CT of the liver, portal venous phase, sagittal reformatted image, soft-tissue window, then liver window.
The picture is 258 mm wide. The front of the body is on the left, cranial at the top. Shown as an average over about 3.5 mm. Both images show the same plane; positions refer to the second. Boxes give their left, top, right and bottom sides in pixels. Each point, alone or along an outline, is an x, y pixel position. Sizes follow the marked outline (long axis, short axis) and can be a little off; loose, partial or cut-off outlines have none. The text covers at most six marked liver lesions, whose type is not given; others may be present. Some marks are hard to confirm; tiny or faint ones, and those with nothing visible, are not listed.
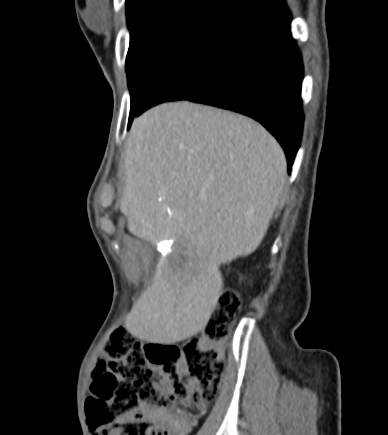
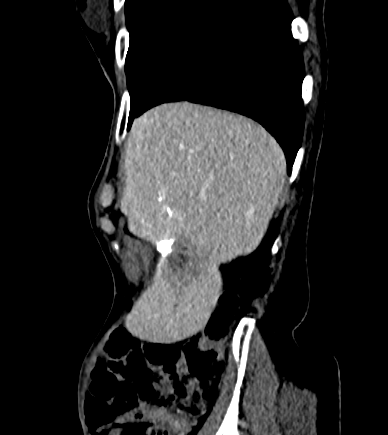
Description: This plane shows a hypoattenuating mass in the right lobe. Its attenuation is about 70 HU; the adjacent liver is about 95 HU. Its attenuation is heterogeneous, from about 50 to 110 HU. A markedly hyperattenuating focus of over 500 HU lies within it at (165, 246). Location on the image: (183, 264).
IMPRESSION: Hypoattenuating mass in the right lobe.